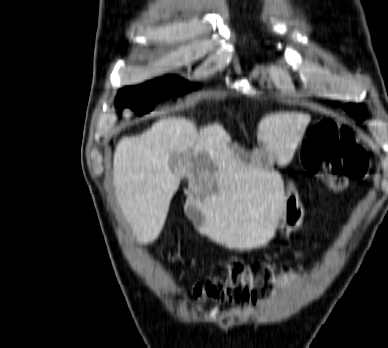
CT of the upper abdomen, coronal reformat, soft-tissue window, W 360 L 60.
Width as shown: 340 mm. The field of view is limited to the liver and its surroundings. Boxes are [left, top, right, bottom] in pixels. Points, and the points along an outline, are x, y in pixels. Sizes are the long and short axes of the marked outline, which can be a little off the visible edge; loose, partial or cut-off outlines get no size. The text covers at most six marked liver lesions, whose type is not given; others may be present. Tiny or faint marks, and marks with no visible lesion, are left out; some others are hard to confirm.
Description: There are three marked areas on this plane; they are parts of two liver lesions. (1a) Hypoattenuating part mainly in the left lobe, 5.4 x 3.5 cm overall, within [168, 148, 217, 201]. (1b) Hypoattenuating part, in the left liver lobe, subcapsular, at (259, 157). (2) Hypoattenuating focal lesion, 2.0 x 1.0 cm, in the left liver lobe, subcapsular, within [187, 205, 203, 224]. Part 1a's attenuation is about 75 HU; the adjacent liver is about 125 HU. It is heterogeneous, ranging from about 45 to 100 HU. Its outline is notched, as when neighboring lesions touch.
Summary: Multiple liver lesions in the left lobe. All are hypoattenuating to the liver.